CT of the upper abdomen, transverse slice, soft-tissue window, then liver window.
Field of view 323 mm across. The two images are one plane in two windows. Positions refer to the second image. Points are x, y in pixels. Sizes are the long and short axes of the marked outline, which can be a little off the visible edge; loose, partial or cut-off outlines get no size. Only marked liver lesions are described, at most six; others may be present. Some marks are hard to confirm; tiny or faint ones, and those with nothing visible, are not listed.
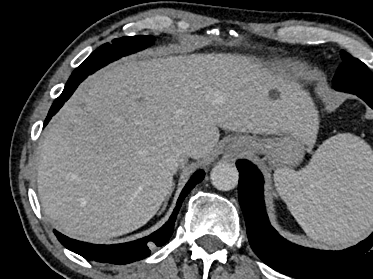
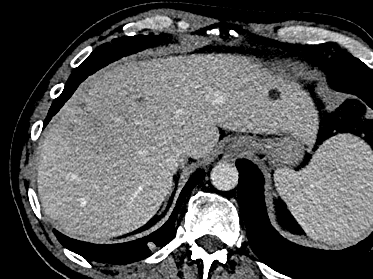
- Findings: This slice shows at least two marked liver lesions. (1) 11 x 11 mm hypoattenuating lesion in the left lobe, at (273, 94). (2) Hypoattenuating lesion in the right lobe, at (80, 105). This slice passes near its upper end.
- Appearance: Lesion 1 measures about 5 HU against about 85 HU in the liver around it. It is well circumscribed.
- Impression: Multiple liver lesions in both lobes, up to 1.1 cm here.